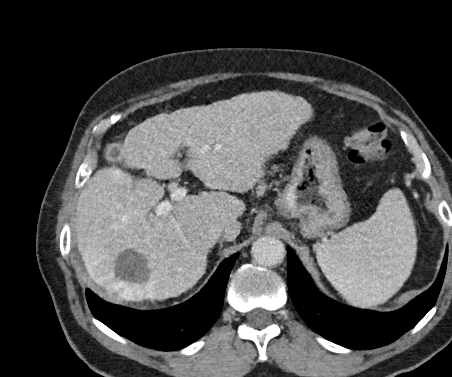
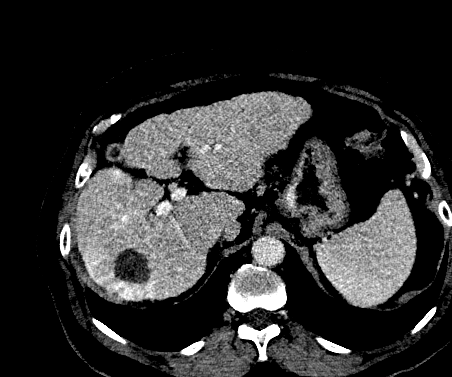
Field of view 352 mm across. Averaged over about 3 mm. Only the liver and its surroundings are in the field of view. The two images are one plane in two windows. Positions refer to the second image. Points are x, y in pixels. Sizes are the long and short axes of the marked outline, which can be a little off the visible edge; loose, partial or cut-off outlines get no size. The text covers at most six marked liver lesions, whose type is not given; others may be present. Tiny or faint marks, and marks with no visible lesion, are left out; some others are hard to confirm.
Portal venous abdominal CT, transverse slice, shown in an abdominal window and a narrow liver window.
On this image: A hypoattenuating lesion is seen in the right lobe, posteriorly; it measures about 3.0 x 2.6 cm on this slice. Its attenuation is about 25 HU; the adjacent liver is about 110 HU. Its margin is well defined.
Conclusion: Hypoattenuating lesion in the right lobe, up to 3.0 cm here.